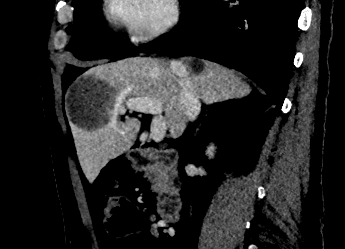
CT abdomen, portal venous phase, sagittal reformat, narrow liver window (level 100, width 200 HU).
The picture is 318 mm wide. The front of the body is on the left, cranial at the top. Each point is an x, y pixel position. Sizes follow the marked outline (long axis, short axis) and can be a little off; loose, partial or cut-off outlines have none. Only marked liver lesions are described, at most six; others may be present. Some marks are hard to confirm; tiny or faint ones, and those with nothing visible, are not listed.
{"findings": "This plane shows two marked liver lesions. (1) Rounded hypoattenuating, poorly enhancing mass, 53 x 46 mm, in the liver, subcapsular, at (89, 101). (2) Rounded hypoattenuating lesion, 18 x 16 mm, in the right liver lobe, subcapsular, at (195, 67).", "appearance": "Lesion 1's attenuation is about 45 HU; the adjacent liver is about 110 HU. It is well defined.", "impression": "Two liver lesions, the largest 5.3 cm on this plane."}